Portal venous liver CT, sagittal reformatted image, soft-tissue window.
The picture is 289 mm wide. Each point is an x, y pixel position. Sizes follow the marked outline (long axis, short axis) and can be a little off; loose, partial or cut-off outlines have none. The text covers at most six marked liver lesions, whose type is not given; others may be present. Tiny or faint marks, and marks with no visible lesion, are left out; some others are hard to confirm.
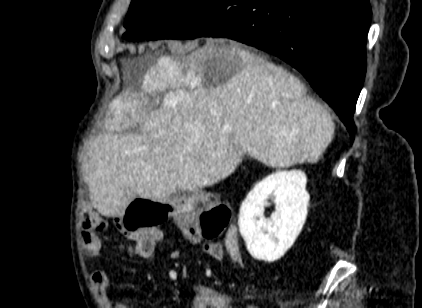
Description: There is a hypoattenuating, poorly enhancing lesion in the right hepatic lobe. It is hypoattenuating to the liver parenchyma by about 65 HU (50 versus 115 HU). Position: (216, 65).
Impression: Hypoattenuating, poorly enhancing lesion in the right hepatic lobe.